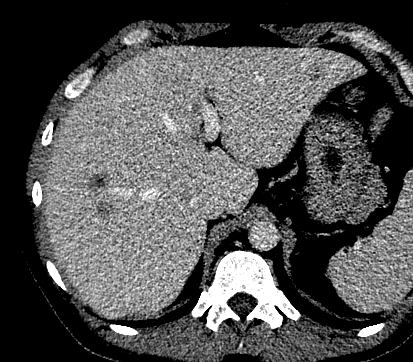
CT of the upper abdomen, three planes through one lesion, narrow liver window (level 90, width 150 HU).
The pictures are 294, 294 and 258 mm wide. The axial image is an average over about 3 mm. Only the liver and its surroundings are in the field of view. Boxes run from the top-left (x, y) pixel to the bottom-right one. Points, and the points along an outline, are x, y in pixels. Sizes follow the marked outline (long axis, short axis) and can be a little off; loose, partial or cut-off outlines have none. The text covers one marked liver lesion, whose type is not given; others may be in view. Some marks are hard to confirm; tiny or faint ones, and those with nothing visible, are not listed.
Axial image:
This slice shows a hypoattenuating lesion in the right liver lobe, about 15 by 12 mm. Its attenuation is about 60 HU; the adjacent liver is about 100 HU. Location on the image: (88, 174) to (106, 190).
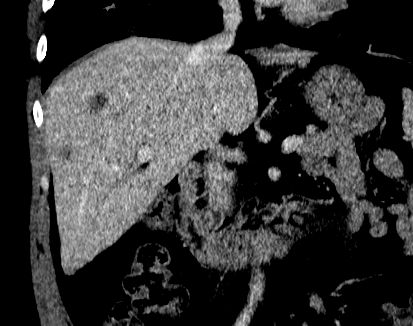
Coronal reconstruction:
16 by 13 mm. Location on the image: (88, 93) to (107, 113).
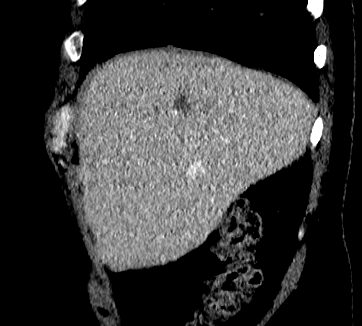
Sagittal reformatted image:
15 by 12 mm. It lies within (175, 94) to (192, 114).
Conclusion: The lesion has a longest axial diameter of 15 mm over all slices, spans 16 mm from top to bottom and holds about 1.3 mL.